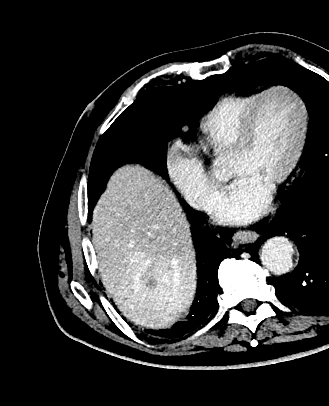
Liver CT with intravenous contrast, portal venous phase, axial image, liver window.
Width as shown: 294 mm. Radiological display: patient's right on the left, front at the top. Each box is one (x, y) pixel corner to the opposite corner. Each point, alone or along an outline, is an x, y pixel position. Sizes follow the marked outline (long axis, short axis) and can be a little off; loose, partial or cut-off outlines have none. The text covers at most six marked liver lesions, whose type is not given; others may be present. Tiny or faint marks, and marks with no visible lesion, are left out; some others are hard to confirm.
On this image: Hypoattenuating focal lesion in the right hepatic lobe, posteriorly. This slice passes near its upper end. It measures about 75 HU against about 110 HU in the liver around it. Location on the image: (150, 281).
IMPRESSION: Hypoattenuating focal lesion in the right hepatic lobe on this slice.